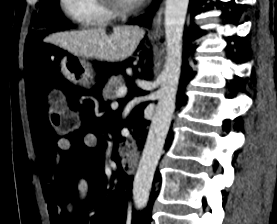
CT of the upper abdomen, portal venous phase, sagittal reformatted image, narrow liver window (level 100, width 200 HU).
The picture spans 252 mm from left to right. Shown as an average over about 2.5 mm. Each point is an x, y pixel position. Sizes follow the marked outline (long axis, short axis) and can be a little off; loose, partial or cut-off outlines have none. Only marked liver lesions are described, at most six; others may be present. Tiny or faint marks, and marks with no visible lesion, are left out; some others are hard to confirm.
{"findings": "This plane shows a hypoattenuating lesion in the left hepatic lobe, about 11 x 8 mm.", "appearance": "It is hypoattenuating to the liver parenchyma by about 95 HU (25 versus 120 HU). It is well circumscribed.", "position": "It lies at (109, 30).", "impression": "Hypoattenuating lesion in the left hepatic lobe, 1.1 cm on this plane."}